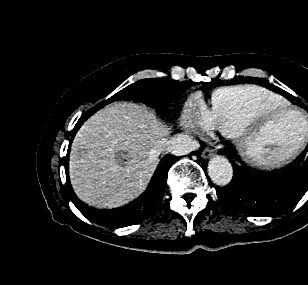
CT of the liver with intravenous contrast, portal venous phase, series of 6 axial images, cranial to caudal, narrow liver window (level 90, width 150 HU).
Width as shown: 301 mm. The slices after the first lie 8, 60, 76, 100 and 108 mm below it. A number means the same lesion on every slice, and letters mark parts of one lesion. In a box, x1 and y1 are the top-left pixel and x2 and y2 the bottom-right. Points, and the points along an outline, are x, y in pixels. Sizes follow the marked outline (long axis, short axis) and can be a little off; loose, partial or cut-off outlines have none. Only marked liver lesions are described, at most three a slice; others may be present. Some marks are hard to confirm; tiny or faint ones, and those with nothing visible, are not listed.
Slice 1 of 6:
Two focal liver lesions are marked on this slice. (1) 18 by 16 mm rounded hypoattenuating lesion in the right liver lobe, within x1=115 y1=149 x2=130 y2=166. (2) Faintly hypoattenuating lesion, in the right lobe, at (81, 152). Lesion 1 is hypoattenuating to the liver parenchyma by about 30 HU (80 versus 110 HU).
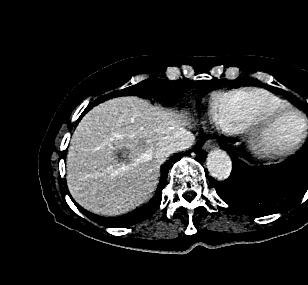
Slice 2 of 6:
(1) Rounded hypoattenuating focal lesion in the right liver lobe, about 19 by 17 mm. It measures about 80 HU against about 110 HU in the liver around it. Its bounding box is x1=114 y1=148 x2=131 y2=164.
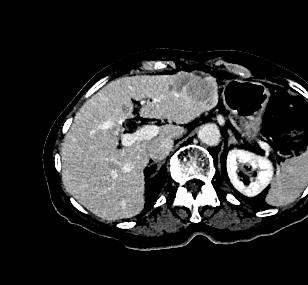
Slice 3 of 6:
(3) This slice shows a hypoattenuating mass mostly in the left hepatic lobe, about 41 by 27 mm. Its attenuation is about 95 HU; the adjacent liver is about 115 HU. It lies within x1=170 y1=73 x2=211 y2=101.
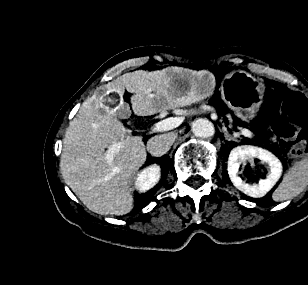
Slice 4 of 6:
(3) There is a hypoattenuating lesion mainly in the left lobe, measuring about 58 by 29 mm overall. It is hypoattenuating to the liver parenchyma by about 25 HU (85 versus 110 HU). It may consist of adjoining lesions. Its outline runs through 168,70 187,71 194,75 203,77 208,83 208,92 204,95 197,95 193,91 191,91 186,95 175,98 167,96 166,104 163,107 155,107 153,104 153,98 157,95 167,95 169,80 166,72.
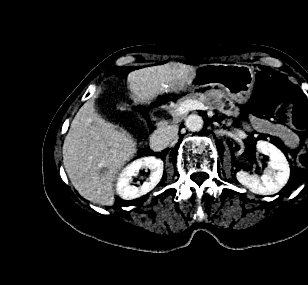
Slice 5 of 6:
(4) A hypoattenuating focal lesion is seen in the right hepatic lobe; it measures about 11 by 9 mm on this slice. It measures about 80 HU against about 105 HU in the liver around it. Its bounding box is x1=98 y1=166 x2=108 y2=175.
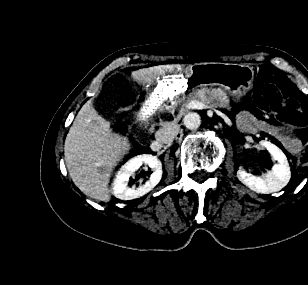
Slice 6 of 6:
(4) A rounded hypoattenuating focal lesion is seen in the right hepatic lobe; it measures about 11 by 9 mm on this slice. Its attenuation is about 85 HU; the adjacent liver is about 105 HU. It lies within x1=98 y1=166 x2=108 y2=174.
Conclusion: These slices show four marked liver lesions in both lobes. The largest is 6.0 x 3.9 x 4.8 cm in extent (transverse x anteroposterior x craniocaudal), about 29 mL.